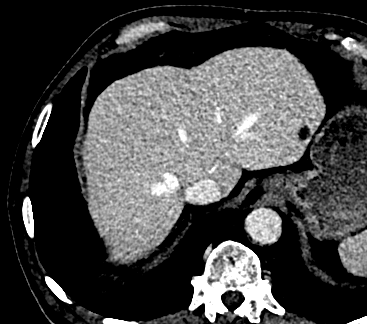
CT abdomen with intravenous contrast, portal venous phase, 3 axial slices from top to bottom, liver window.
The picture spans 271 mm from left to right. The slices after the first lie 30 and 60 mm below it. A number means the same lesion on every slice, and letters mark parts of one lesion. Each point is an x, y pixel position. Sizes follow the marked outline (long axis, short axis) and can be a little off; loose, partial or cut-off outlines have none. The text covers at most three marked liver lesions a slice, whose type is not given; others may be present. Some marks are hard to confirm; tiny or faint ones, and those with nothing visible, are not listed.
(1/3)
(1) There is an ovoid hypoattenuating lesion in the left hepatic lobe, measuring about 1.1 x 0.8 cm. It is well defined. Position: (304, 132).
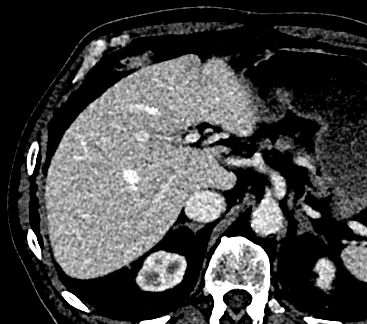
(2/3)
No marked lesion here. Liver attenuation is about 110 HU.
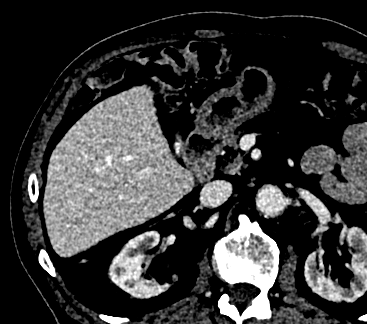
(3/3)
No liver lesion is outlined on this slice. The liver measures about 110 HU.
Conclusion: One liver lesion is marked in the scan in the left lobe. It is 0.9 x 1.1 x 0.9 cm in extent (transverse x anteroposterior x craniocaudal), about 0.38 mL.